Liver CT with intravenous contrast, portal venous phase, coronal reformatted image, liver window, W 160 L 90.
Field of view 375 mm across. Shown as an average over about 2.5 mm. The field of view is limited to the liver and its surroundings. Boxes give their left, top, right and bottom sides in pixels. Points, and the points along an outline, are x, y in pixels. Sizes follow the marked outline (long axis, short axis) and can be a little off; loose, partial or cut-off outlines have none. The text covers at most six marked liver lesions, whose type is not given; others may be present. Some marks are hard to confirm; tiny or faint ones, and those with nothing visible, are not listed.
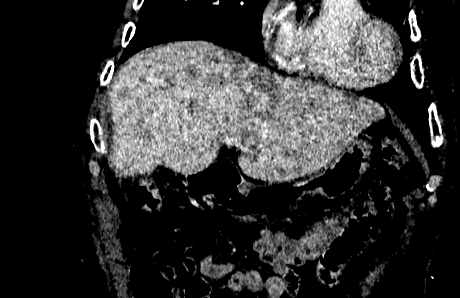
On this image: There are at least five marked areas on this plane; they are parts of at least four liver lesions. (1) Large hypoattenuating lesion in the left liver lobe, at (259, 93). (2a) Hypoattenuating part in the right liver lobe, at (125, 93). This plane passes near its edge. (2b) Hypoattenuating part, in the right hepatic lobe, at (142, 132). This plane passes near its edge. (3) Hypoattenuating focal lesion, 10 x 10 mm, in the liver, within left=186, top=68, right=197, bottom=79. (4) Hypoattenuating lesion, 9 x 6 mm, in the liver, within left=188, top=101, right=195, bottom=111. Lesion 1 is hypoattenuating to the liver parenchyma by about 25 HU (85 versus 110 HU). It enhances unevenly, from about 55 to 125 HU. It could be a cluster of lesions or two adjacent lesions that have merged.
Summary: Multiple liver lesions in both lobes. All are hypoattenuating to the liver.